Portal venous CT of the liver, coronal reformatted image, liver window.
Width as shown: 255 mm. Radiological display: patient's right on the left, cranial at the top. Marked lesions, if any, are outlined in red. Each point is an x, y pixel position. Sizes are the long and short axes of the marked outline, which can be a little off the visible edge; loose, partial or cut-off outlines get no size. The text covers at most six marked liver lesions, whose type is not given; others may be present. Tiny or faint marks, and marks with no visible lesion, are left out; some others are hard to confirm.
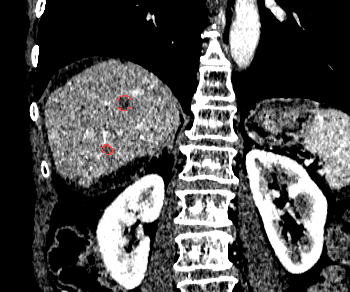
FINDINGS: Two marked liver lesions are seen on this plane. (1) Round hypoattenuating lesion, 10 x 10 mm, in the right liver lobe, at (124, 102). (2) Hypoattenuating lesion, 7 mm, in the right lobe, at (106, 149). Lesion 2 is too small to characterize. Lesion 1 measures about 65 HU against about 115 HU in the liver around it.
Impression: Multiple liver lesions in the right lobe, up to 1.0 cm here.